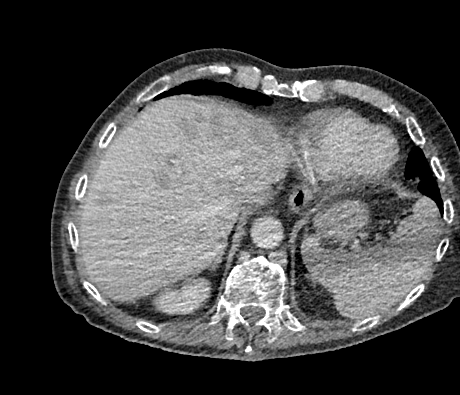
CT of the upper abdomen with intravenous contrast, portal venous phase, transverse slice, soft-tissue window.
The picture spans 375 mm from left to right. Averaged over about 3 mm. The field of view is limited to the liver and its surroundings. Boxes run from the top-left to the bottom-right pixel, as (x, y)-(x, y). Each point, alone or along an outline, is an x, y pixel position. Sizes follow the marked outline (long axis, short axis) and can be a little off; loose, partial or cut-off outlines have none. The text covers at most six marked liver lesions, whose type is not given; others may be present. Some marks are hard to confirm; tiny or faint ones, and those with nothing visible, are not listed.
Findings: This slice shows four marked liver lesions. (1) Large hypoattenuating mass lesion in the left liver lobe, at (252, 137). (2) Hypoattenuating lesion, 22 by 20 mm, in the liver, within (178, 115)-(203, 139). (3) 14 by 12 mm hypoattenuating focal lesion in the right lobe, within (155, 172)-(169, 188). (4) 14 by 12 mm rounded hypoattenuating focal lesion in the right hepatic lobe, within (95, 191)-(112, 205). Lesion 1's attenuation is about 85 HU; the adjacent liver is about 105 HU.
Conclusion: Multiple liver lesions in both lobes. All are hypoattenuating to the liver.